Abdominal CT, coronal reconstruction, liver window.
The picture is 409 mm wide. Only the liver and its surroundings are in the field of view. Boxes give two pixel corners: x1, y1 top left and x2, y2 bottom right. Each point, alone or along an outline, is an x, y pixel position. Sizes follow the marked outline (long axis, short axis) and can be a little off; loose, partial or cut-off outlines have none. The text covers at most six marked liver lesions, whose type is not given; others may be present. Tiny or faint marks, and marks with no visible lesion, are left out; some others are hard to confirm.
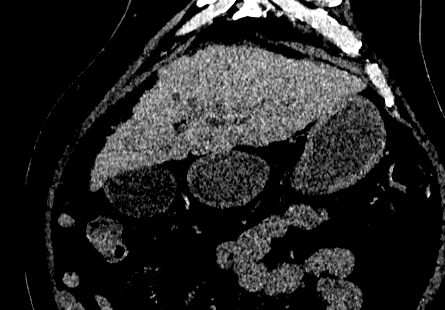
FINDINGS: This plane shows at least two marked liver lesions. (1) Lesion, 10 x 9 mm, in the liver, within x1=188 y1=98 x2=196 y2=108. (2) 8 x 6 mm focal lesion in the liver, within x1=173 y1=93 x2=179 y2=100. At this size, lesion 2 is too small to characterize.
Summary: Multiple liver lesions, up to 1.0 cm here.